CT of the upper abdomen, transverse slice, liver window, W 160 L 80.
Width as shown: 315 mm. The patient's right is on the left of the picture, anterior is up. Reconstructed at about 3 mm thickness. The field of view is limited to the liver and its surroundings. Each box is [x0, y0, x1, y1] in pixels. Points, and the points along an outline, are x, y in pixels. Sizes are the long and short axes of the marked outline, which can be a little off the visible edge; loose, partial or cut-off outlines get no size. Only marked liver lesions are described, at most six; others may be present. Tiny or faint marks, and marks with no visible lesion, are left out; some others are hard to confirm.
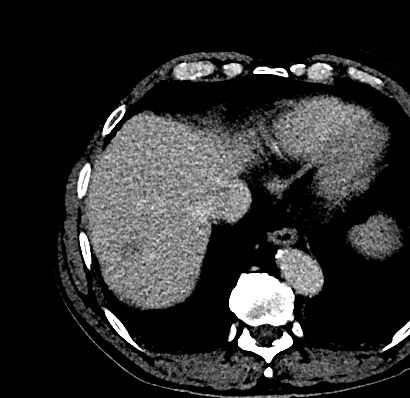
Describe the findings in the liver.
This slice shows a hypoattenuating focal lesion in the right hepatic lobe.
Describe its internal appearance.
Its attenuation is about 65 HU; the adjacent liver is about 85 HU.
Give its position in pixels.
Position: (128, 251).